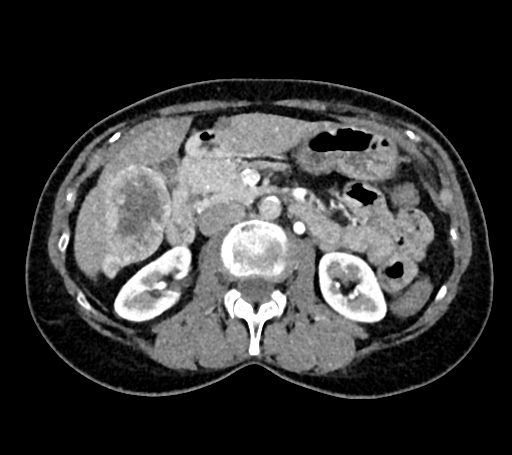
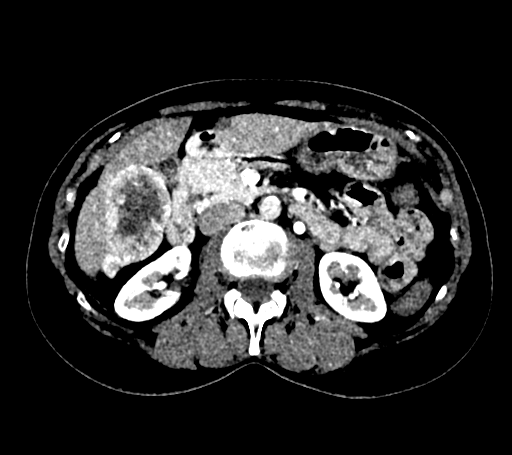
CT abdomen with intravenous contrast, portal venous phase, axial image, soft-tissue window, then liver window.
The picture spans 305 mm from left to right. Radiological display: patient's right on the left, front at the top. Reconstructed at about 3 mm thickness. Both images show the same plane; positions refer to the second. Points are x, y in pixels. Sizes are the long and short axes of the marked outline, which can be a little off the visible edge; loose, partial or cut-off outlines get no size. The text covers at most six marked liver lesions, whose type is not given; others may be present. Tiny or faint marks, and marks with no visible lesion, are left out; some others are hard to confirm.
FINDINGS: This slice shows a heterogeneously enhancing mass lesion in the right liver lobe, subcapsular, about 55 x 38 mm. It is partially enhancing, ranging from about 30 to 140 HU.
Impression: Heterogeneously enhancing mass lesion in the right liver lobe, up to 5.5 cm here.